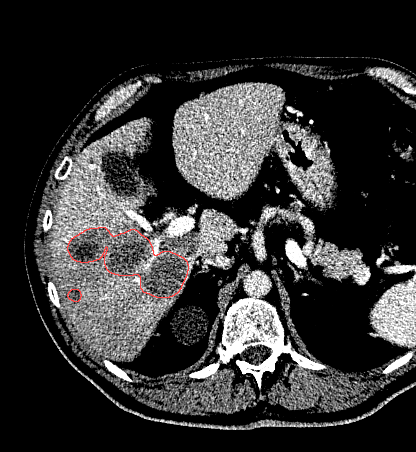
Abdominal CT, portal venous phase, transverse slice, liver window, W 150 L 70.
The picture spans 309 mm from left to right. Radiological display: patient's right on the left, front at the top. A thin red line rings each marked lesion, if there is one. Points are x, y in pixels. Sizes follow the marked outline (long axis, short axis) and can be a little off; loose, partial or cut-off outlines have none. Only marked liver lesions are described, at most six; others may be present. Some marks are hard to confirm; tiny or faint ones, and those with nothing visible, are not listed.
Findings: Two focal liver lesions are marked on this slice. (1) Poorly enhancing, hypoattenuating lesion in the right hepatic lobe, 9.0 x 3.4 cm overall, at (130, 253). (2) 0.9 cm hypoattenuating lesion in the right liver lobe, toward the back, at (75, 295). Lesion 1 measures about 50 HU against about 85 HU in the liver around it. It could be a cluster of lesions or two adjacent lesions that have merged.
Conclusion: Two liver lesions in the right lobe, the largest 9.0 cm on this slice.